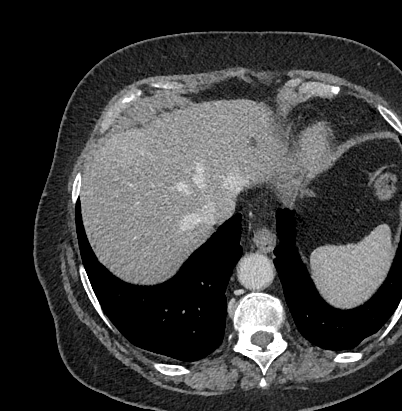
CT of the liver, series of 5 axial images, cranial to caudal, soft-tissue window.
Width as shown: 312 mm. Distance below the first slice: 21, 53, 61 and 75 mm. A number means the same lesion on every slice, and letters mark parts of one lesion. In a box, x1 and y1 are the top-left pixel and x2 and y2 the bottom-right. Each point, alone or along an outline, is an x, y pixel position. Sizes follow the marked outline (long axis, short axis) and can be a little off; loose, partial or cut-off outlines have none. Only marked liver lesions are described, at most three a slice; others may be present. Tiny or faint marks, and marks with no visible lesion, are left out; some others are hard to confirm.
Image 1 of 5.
(1) A hypoattenuating lesion is seen in the left hepatic lobe; it measures about 0.7 cm on this slice. At this size it is too small to characterize. It lies within x1=250 y1=138 x2=256 y2=146.
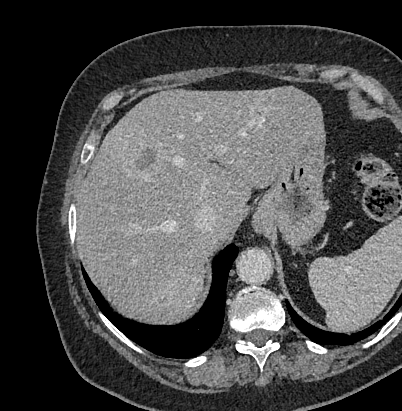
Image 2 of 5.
(2) An ovoid hypoattenuating lesion is seen in the liver; it measures about 1.9 x 1.3 cm on this slice. Its attenuation is about 40 HU; the adjacent liver is about 85 HU. Location on the image: x1=136 y1=148 x2=155 y2=169.
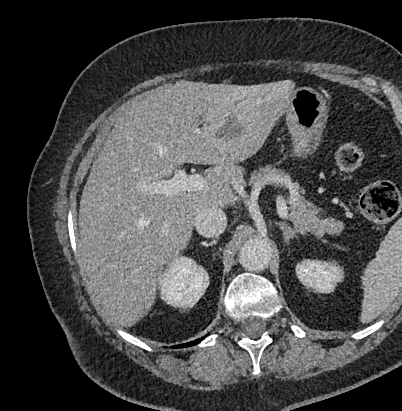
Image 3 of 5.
(3) There is a hypoattenuating lesion in the left liver lobe, measuring about 2.3 x 1.9 cm. It measures about 35 HU against about 80 HU in the liver around it. Location on the image: x1=215 y1=115 x2=243 y2=140.
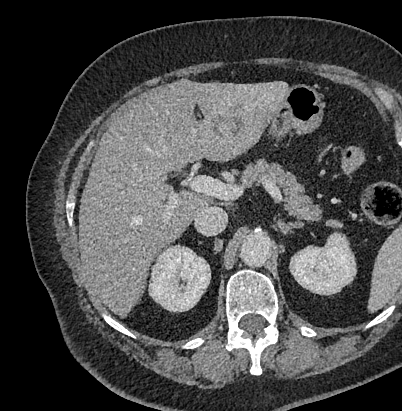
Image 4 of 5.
(3) A faintly hypoattenuating focal lesion is seen in the left hepatic lobe. It is hypoattenuating to the liver parenchyma by about 15 HU (65 versus 80 HU). It lies at (233, 126).
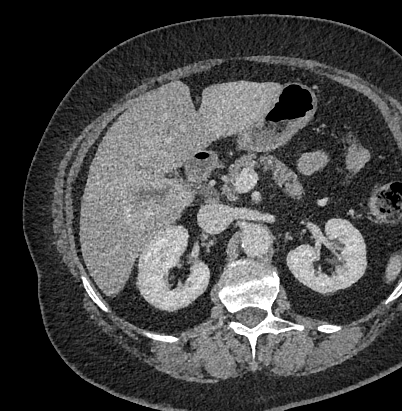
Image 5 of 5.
(4) There is a hypoattenuating lesion in the right hepatic lobe, measuring about 2.5 x 1.1 cm. It measures about 25 HU against about 80 HU in the liver around it. It lies within x1=138 y1=187 x2=168 y2=201.
Conclusion: These slices show four marked liver lesions in both lobes.